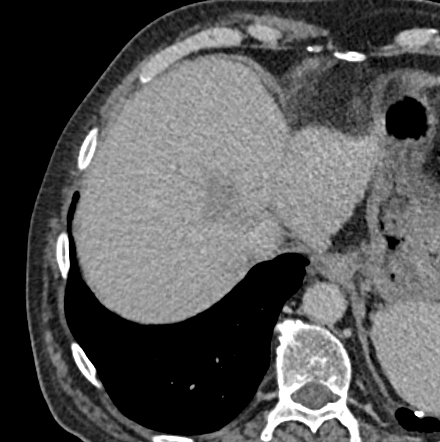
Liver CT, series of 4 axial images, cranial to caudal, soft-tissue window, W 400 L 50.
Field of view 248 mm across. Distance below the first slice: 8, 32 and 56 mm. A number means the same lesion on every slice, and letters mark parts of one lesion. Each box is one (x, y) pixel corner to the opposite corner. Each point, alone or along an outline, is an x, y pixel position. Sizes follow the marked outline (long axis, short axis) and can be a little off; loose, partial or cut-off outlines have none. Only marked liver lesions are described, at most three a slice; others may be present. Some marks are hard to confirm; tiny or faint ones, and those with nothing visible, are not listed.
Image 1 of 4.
(1) There is a hypoattenuating lesion in the liver. This slice passes near its upper end. It measures about 65 HU against about 95 HU in the liver around it. Position: (221, 199).
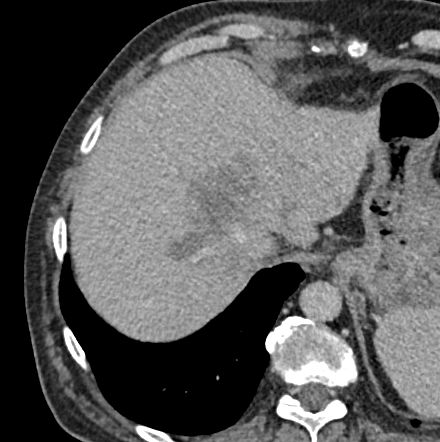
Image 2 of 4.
One marked liver lesion appears as at least two separate parts on this slice. (1a) Large hypoattenuating part in the liver, at (228, 196). (1b) Hypoattenuating part in the liver, at (232, 260). Part 1a measures about 60 HU against about 95 HU in the liver around it. Its attenuation is heterogeneous, from about 30 to 95 HU.
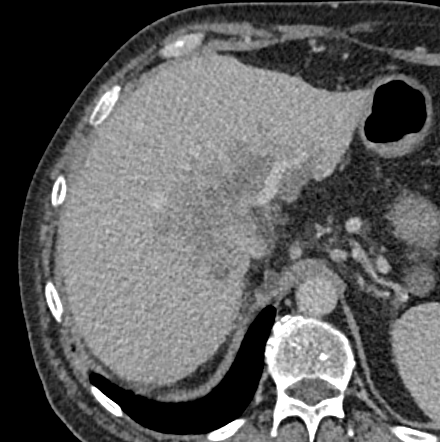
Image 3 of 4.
(1) A large lobulated hypoattenuating mass is seen in the liver, abutting the liver capsule. It is hypoattenuating to the liver parenchyma by about 30 HU (65 versus 95 HU). It is heterogeneous, ranging from about 30 to 110 HU. Position: (203, 214).
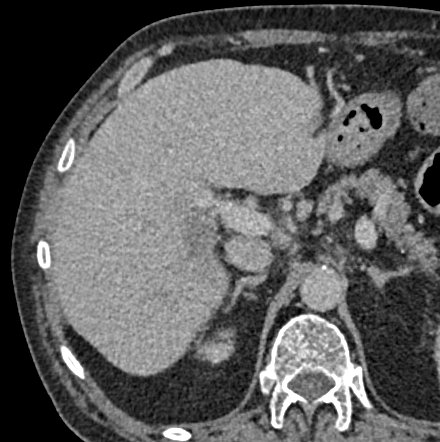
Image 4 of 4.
Two focal liver lesions are marked on this slice. (1) Hypoattenuating lesion mostly in the right hepatic lobe, subcapsular, at (198, 233). This slice passes near its lower end. (2) Hypoattenuating lesion, in the right lobe, posteriorly, at (161, 295). This slice passes near its upper end. Lesion 1 is hypoattenuating to the liver parenchyma by about 30 HU (65 versus 95 HU). Its attenuation is heterogeneous, from about 35 to 95 HU.
Impression: Two marked liver lesions are seen on these slices in both lobes.